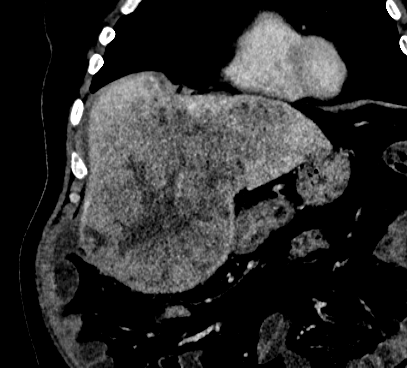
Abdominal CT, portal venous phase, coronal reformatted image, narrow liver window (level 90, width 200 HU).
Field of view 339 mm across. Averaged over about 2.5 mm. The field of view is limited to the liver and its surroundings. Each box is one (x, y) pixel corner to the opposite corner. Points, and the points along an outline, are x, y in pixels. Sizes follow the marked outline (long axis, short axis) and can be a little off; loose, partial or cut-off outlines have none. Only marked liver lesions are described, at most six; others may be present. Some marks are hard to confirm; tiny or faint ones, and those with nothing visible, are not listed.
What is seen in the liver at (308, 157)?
Hypoattenuating lesion in the left hepatic lobe. This plane passes near its edge.
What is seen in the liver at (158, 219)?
Large hypoattenuating lesion in the liver, subcapsular. It is hypoattenuating to the liver parenchyma by about 30 HU (65 versus 95 HU). It is partially enhancing, ranging from about 25 to 95 HU. It could be a cluster of lesions or two adjacent lesions that have merged.